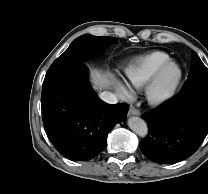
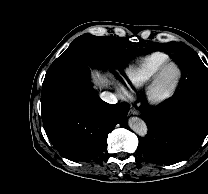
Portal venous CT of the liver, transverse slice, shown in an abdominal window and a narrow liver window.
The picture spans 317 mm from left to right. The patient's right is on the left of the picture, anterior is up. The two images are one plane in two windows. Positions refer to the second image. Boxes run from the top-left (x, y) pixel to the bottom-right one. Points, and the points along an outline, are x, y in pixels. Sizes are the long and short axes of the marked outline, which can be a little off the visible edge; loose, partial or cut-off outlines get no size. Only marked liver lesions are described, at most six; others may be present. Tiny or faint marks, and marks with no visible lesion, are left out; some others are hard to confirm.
Findings: There is a lesion in the left lobe. This slice passes near its upper end. Position: (112, 80).
Impression: Lesion in the left lobe on this slice.